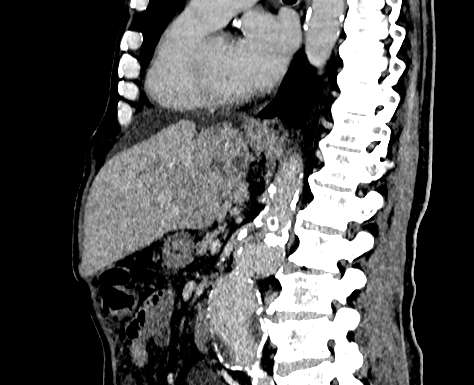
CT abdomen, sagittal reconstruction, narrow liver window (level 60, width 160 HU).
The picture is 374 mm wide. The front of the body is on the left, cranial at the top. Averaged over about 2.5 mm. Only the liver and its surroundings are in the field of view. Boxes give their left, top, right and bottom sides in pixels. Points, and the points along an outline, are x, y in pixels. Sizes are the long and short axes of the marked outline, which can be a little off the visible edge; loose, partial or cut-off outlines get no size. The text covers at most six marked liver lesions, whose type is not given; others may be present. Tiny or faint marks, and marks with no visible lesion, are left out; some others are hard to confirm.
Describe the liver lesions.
This plane shows a heterogeneous lesion mainly in the left lobe. Only its margin lies in this plane.
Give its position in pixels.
Location on the image: (225, 146).